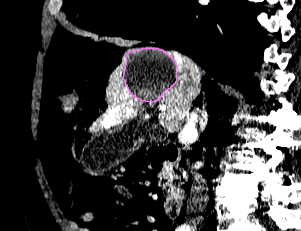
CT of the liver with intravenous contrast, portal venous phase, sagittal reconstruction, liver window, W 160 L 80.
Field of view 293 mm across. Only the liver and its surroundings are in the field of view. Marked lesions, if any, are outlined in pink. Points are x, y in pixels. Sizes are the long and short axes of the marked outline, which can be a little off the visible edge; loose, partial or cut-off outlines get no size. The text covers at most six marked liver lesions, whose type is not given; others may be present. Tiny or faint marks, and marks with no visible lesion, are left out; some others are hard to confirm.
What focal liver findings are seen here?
There is a round hypoattenuating mass lesion mostly in the left hepatic lobe, measuring about 5.3 x 5.1 cm.
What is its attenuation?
It measures about 30 HU against about 110 HU in the liver around it.